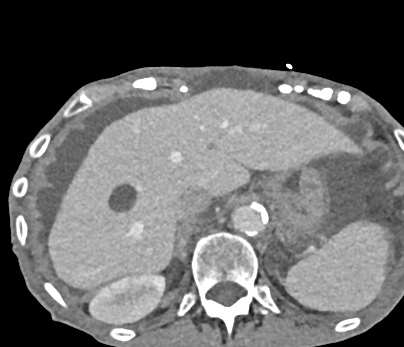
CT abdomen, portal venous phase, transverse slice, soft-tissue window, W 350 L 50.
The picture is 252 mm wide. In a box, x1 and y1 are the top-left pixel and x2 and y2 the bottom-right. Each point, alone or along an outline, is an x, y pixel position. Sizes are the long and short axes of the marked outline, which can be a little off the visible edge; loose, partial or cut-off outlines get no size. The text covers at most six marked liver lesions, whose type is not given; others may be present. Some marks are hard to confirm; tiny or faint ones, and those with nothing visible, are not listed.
FINDINGS: Hypoattenuating lesion in the right hepatic lobe, about 17 by 13 mm. It is hypoattenuating to the liver parenchyma by about 95 HU (15 versus 110 HU). Its margin is well defined. Its edge follows 121,186 128,186 133,192 133,198 127,209 118,211 112,207 110,200 115,190.
IMPRESSION: Hypoattenuating lesion in the right hepatic lobe, up to 1.7 cm here.